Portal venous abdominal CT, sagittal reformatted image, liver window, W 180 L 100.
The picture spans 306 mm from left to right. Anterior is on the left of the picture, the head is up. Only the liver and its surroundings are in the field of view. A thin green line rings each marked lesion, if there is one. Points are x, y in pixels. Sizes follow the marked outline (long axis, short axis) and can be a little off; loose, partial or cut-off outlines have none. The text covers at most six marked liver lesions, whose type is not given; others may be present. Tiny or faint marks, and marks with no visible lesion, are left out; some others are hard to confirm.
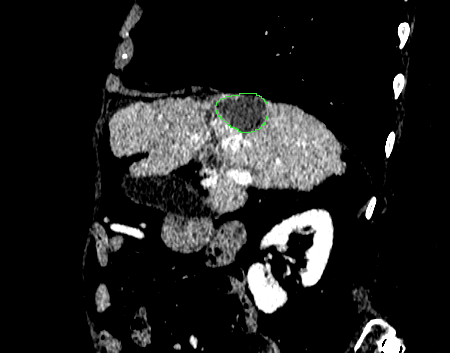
Oval poorly enhancing, hypoattenuating lesion in the right hepatic lobe, subcapsular, about 35 by 26 mm. It measures about 55 HU against about 125 HU in the liver around it.